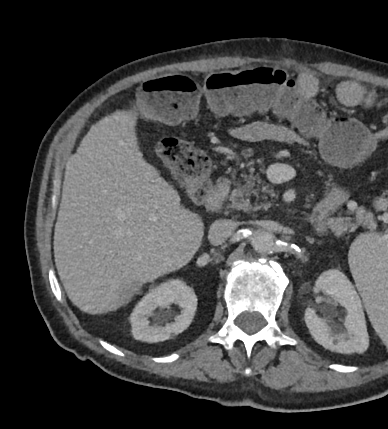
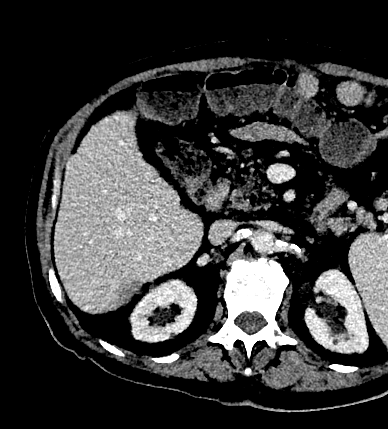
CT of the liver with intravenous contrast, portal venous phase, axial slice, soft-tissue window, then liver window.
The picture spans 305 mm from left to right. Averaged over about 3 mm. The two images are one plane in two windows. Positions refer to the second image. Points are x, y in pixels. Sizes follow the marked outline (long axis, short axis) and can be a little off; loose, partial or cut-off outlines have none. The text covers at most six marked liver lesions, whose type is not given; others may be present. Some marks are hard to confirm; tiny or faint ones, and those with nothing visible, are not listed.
Findings: Oval hypoattenuating lesion in the right lobe, posteriorly, subcapsular. It is larger on the slices above. Its attenuation is about 45 HU; the adjacent liver is about 75 HU. Location on the image: (127, 290).
IMPRESSION: Oval hypoattenuating lesion in the right lobe.